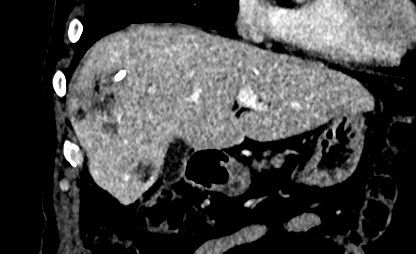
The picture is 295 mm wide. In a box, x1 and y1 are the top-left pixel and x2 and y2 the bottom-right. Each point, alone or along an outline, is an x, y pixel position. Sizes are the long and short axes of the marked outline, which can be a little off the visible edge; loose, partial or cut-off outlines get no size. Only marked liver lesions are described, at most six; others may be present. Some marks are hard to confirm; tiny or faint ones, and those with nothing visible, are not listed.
CT of the upper abdomen with intravenous contrast, portal venous phase, coronal reformatted image, liver window, W 160 L 90.
Findings: There are four marked areas on this plane; they are parts of three liver lesions. (1a) Hypoattenuating part in the right hepatic lobe, at (99, 98). (2) Round hypoattenuating, poorly enhancing focal lesion in the liver, at (144, 170). Only its margin lies in this plane. (1b) Rounded hypoattenuating part, 12 by 10 mm, in the right liver lobe, within x1=102 y1=120 x2=117 y2=133. (3) Hypoattenuating lesion in the left lobe, at (336, 114). Part 1a is hypoattenuating to the liver parenchyma by about 30 HU (70 versus 100 HU). It is partially enhancing, ranging from about 30 to 90 HU.
Conclusion: Multiple liver lesions in both lobes. All are hypoattenuating to the liver.